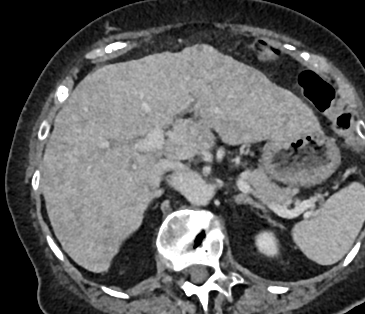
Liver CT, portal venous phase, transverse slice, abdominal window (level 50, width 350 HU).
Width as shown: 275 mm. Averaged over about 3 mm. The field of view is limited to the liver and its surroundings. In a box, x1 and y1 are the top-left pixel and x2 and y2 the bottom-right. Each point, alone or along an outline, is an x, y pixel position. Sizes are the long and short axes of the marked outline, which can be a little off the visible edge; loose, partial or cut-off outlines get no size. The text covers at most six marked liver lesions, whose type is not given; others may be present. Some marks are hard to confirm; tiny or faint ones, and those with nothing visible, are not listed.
Description: There is a hypoattenuating focal lesion in the left hepatic lobe, subcapsular, measuring about 6 mm. At this size it is too small to characterize. Outline: 197,45 201,45 202,49 200,51 196,50.
Summary: Hypoattenuating focal lesion in the left hepatic lobe, 6 mm on this slice.